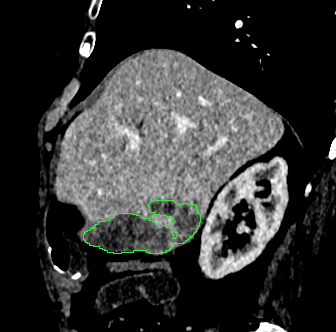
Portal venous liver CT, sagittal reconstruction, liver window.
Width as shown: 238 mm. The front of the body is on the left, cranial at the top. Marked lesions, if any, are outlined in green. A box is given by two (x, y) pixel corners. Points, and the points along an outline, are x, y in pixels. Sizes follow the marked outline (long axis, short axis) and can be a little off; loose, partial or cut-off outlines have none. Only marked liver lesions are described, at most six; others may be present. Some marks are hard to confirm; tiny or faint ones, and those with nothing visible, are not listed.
Findings: This plane shows a lobulated hypoattenuating lesion mainly in the right lobe, abutting the liver capsule, about 8.3 x 3.0 cm overall. It measures about 65 HU against about 110 HU in the liver around it. It could be a cluster of lesions or two adjacent lesions that have merged.
IMPRESSION: Lobulated hypoattenuating lesion, 8.3 cm, mainly in the right lobe.